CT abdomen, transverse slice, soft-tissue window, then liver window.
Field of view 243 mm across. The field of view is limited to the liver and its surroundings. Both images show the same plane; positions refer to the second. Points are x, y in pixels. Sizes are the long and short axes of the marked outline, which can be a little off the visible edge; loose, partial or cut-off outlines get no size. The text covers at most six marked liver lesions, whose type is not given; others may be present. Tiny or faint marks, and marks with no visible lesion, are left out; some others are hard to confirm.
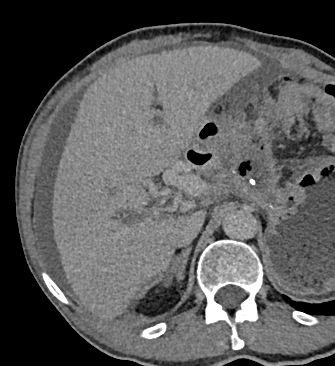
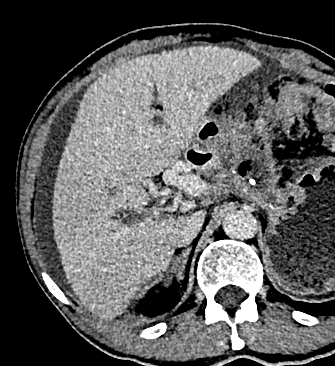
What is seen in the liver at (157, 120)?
Hypoattenuating lesion in the liver, about 10 by 8 mm. It measures about 25 HU against about 75 HU in the liver around it.
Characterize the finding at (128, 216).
Hypoattenuating lesion in the right lobe. Its attenuation is about 30 HU; the adjacent liver is about 70 HU.
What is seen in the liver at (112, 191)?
Hypoattenuating lesion in the right lobe, about 7 mm. At this size it is too small to characterize.